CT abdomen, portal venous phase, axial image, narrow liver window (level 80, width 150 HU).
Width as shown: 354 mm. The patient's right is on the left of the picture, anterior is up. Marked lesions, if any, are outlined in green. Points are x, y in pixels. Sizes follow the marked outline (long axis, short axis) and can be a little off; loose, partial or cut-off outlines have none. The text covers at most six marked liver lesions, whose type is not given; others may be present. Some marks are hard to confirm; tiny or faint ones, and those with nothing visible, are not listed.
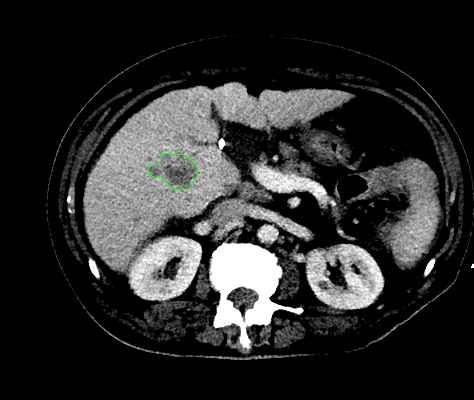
This slice shows an oval hypoattenuating lesion in the liver, about 36 x 25 mm. It measures about 70 HU against about 100 HU in the liver around it.